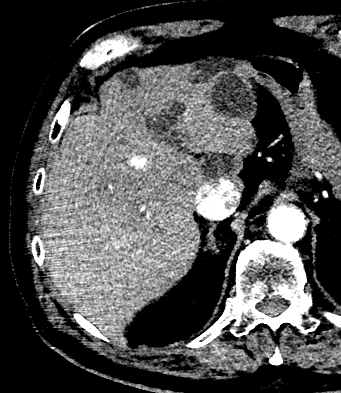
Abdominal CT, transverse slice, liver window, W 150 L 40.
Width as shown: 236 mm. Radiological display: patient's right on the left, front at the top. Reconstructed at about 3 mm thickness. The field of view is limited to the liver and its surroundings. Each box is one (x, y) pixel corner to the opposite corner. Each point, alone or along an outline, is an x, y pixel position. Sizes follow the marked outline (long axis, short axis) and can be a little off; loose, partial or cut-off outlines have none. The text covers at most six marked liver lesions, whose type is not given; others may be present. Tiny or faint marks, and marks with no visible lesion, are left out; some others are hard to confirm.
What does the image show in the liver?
There are four marked areas on this slice; they are parts of three liver lesions. (1a) Lobulated hypoattenuating part, 5.2 x 3.1 cm overall, mostly in the left hepatic lobe, within (195, 56) to (254, 117). (2) Oval hypoattenuating lesion, 2.5 x 1.8 cm, in the liver, within (201, 153) to (236, 178). (1b) Hypoattenuating part, in the liver, at (173, 112). (3) 1.4 x 1.2 cm rounded hypoattenuating lesion in the right hepatic lobe, toward the front, abutting the liver capsule, within (120, 71) to (139, 88).
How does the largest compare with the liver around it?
Part 1a measures about 5 HU against about 45 HU in the liver around it. It may consist of adjoining lesions.